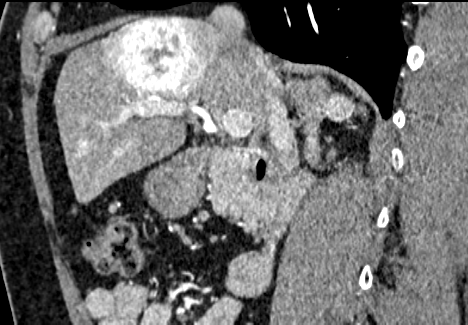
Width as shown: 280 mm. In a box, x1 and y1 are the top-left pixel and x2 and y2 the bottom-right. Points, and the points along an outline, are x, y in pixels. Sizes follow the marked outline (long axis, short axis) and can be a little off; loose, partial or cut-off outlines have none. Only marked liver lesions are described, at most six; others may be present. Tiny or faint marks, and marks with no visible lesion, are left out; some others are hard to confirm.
CT of the upper abdomen, sagittal reconstruction, soft-tissue window.
This plane shows a hyperattenuating lesion in the liver, abutting the liver capsule, about 7.0 x 4.3 cm. It measures about 210 HU against about 90 HU in the liver around it. Its attenuation is heterogeneous. Its bounding box is x1=101 y1=18 x2=216 y2=89.